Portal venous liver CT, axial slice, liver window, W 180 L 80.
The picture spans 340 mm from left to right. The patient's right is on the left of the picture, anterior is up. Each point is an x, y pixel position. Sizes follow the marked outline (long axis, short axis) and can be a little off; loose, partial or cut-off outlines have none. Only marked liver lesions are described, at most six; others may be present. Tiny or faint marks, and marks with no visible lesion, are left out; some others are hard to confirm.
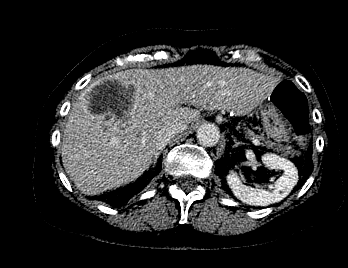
There is a rounded hypoattenuating, poorly enhancing lesion mainly in the right lobe, measuring about 50 by 44 mm. It measures about 40 HU against about 90 HU in the liver around it.